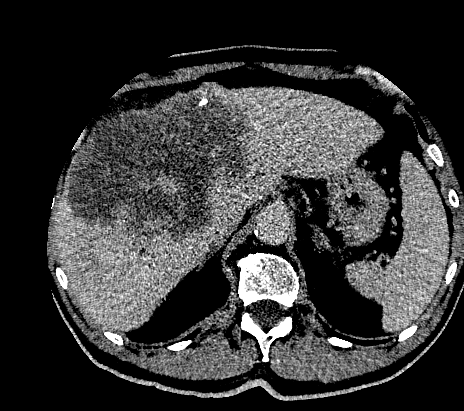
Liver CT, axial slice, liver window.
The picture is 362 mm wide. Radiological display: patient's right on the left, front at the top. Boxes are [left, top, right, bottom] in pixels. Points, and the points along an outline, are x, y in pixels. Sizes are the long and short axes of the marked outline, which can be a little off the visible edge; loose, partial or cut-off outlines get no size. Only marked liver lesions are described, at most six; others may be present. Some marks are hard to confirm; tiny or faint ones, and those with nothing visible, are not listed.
On this image: A hypoattenuating mass lesion is seen in the liver; it measures about 155 by 109 mm on this slice. It measures about 40 HU against about 75 HU in the liver around it. It contains markedly hyperattenuating material (over 1000 HU) at (204, 101). It lies within [67, 89, 247, 239].
Conclusion: Hypoattenuating mass lesion, 15.5 cm, in the liver.